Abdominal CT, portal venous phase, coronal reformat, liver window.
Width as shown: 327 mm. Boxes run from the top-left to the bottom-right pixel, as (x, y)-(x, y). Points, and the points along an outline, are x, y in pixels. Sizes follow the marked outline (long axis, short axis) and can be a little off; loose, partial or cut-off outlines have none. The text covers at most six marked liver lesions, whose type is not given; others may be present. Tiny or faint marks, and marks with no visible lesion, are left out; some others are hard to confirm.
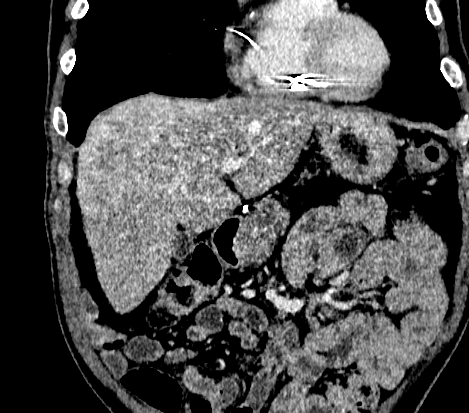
Description: This plane shows a lobulated mass lesion with heterogeneous enhancement in the liver. It ranges from about 55 to 115 HU. It could be a cluster of lesions or two adjacent lesions that have merged. It lies at (191, 136).
Conclusion: Lobulated mass lesion with heterogeneous enhancement in the liver.